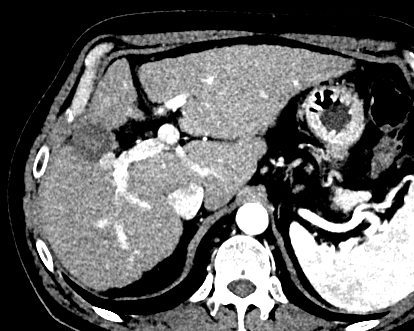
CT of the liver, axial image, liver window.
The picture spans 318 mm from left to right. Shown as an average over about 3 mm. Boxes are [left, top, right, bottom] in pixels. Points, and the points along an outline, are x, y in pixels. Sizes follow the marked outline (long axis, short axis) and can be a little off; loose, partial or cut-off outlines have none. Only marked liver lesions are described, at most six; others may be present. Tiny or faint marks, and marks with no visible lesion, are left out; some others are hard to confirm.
On this image: Rounded hypoattenuating mass lesion in the right lobe, about 35 x 32 mm. Its attenuation is about 35 HU; the adjacent liver is about 60 HU. Its edge follows 86,121 99,121 103,123 112,132 114,138 113,148 95,162 91,162 78,157 73,152 72,147 70,145 72,135 76,129.
IMPRESSION: Rounded hypoattenuating mass lesion, 3.5 cm, in the right lobe.